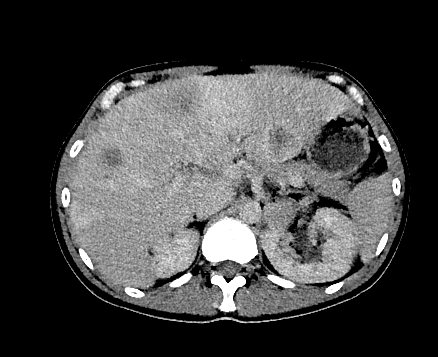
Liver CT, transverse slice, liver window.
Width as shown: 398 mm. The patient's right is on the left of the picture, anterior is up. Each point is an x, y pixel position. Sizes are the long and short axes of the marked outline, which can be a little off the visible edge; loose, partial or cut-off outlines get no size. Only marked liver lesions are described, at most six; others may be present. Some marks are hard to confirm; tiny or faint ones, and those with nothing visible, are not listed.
Description: Three focal liver lesions are marked on this slice. (1) Mildly hypoattenuating mass mostly in the left hepatic lobe, at (185, 100). (2) Hypoattenuating lesion in the left liver lobe, at (279, 138). (3) Round hypoattenuating lesion, in the right lobe, at (111, 157). It is larger on the slices above. Lesion 1 is hypoattenuating to the liver parenchyma by about 10 HU (70 versus 80 HU).
Summary: Three liver lesions in both lobes on this slice. All are hypoattenuating to the liver.